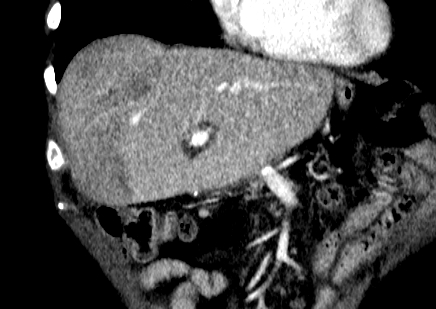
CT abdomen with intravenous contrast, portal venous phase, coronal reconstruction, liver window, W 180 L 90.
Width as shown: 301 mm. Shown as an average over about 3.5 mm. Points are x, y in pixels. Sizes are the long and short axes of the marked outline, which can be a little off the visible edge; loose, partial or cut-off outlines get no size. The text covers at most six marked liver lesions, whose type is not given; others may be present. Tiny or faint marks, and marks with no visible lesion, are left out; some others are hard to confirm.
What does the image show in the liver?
Large hypoattenuating mass lesion in the right lobe.
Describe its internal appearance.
Its attenuation is about 85 HU; the adjacent liver is about 105 HU.
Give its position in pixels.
Position: (98, 168).